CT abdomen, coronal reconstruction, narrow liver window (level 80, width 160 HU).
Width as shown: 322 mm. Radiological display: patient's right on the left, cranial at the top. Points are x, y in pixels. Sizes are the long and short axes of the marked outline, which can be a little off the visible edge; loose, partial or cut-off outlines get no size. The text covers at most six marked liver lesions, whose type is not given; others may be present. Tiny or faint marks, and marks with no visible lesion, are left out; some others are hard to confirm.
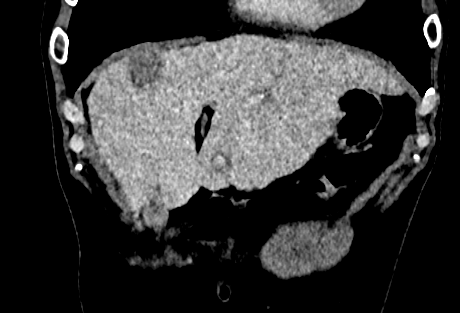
This plane shows a hypoattenuating lesion in the liver, about 3.2 x 2.6 cm. It is hypoattenuating to the liver parenchyma by about 30 HU (70 versus 100 HU).